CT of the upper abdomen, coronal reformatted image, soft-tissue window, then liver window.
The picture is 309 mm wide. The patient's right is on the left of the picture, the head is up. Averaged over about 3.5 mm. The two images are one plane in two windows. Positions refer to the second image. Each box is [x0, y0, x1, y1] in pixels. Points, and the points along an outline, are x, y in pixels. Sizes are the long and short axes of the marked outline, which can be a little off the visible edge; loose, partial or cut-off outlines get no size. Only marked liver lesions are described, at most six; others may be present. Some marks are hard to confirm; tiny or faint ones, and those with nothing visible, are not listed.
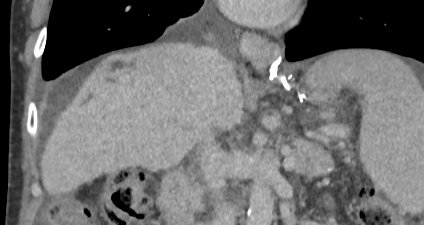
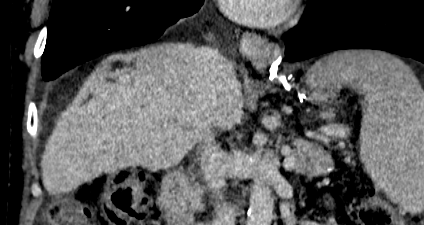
Description: There is a hypoattenuating lesion in the right lobe. It measures about 40 HU against about 80 HU in the liver around it. It lies at (121, 66).
IMPRESSION: Hypoattenuating lesion in the right lobe on this plane.